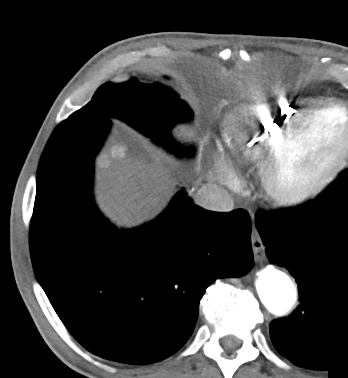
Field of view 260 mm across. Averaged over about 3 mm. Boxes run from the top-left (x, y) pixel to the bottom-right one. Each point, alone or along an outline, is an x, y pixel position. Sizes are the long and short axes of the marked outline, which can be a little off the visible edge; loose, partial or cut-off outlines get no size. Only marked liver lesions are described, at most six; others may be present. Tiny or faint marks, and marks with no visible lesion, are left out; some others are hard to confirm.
CT of the upper abdomen, transverse slice, soft-tissue window.
On this image: One marked liver lesion appears as two separate parts on this slice. (1a) Round hyperattenuating part in the right hepatic lobe, at (104, 161). It is larger on the slices below. (1b) Rounded hyperattenuating part in the liver, at (118, 152). This slice passes near its upper end. Part 1a's attenuation is about 70 HU; the adjacent liver is about 40 HU.